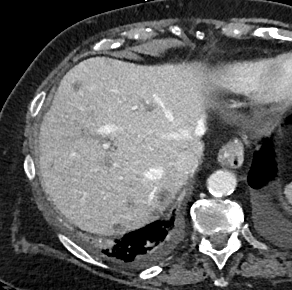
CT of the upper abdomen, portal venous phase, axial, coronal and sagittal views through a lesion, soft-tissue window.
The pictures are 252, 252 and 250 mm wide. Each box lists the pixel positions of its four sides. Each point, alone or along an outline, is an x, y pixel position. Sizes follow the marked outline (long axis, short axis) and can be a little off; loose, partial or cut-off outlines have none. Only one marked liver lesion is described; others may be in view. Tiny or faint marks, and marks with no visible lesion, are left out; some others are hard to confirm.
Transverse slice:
Hypoattenuating, poorly enhancing focal lesion in the right liver lobe, posteriorly, about 15 by 14 mm. It measures about 45 HU against about 110 HU in the liver around it. Outline: (161, 189) (166, 189) (171, 194) (170, 202) (165, 205) (160, 204) (157, 200) (156, 193).
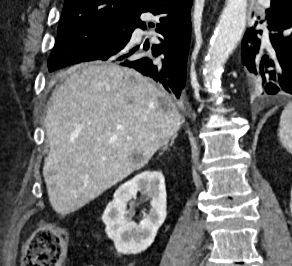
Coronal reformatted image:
17 by 14 mm. Its edge follows (159, 96) (165, 96) (169, 98) (172, 105) (171, 110) (164, 113) (163, 111) (158, 109) (156, 100) (157, 97).
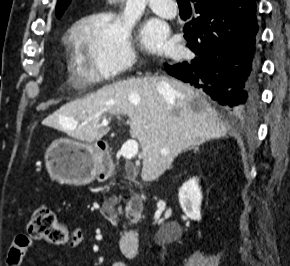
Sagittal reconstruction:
16 by 15 mm. Its outline runs through (196, 96) (201, 97) (205, 104) (204, 110) (200, 111) (199, 113) (196, 113) (195, 111) (193, 111) (189, 106) (189, 102) (193, 97).
Impression: The lesion is 1.5 x 1.5 x 1.5 cm in extent (transverse x anteroposterior x craniocaudal), about 1.6 mL.